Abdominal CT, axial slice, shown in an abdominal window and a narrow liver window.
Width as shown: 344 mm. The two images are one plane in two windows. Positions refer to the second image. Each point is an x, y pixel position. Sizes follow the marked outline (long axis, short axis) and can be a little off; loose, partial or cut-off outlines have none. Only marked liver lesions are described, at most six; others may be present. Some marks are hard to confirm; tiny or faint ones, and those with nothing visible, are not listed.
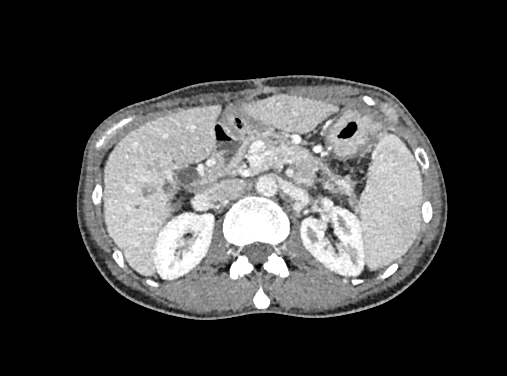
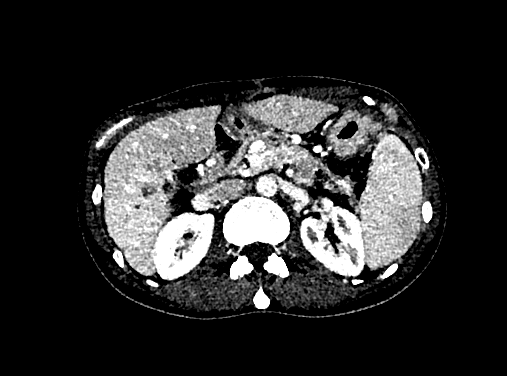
On this image: One marked liver lesion appears as two separate parts on this slice. (1a) Hypoattenuating part, in the right liver lobe, at (148, 190). (1b) 8 mm hypoattenuating part in the right lobe, at (167, 187). Part 1a's attenuation is about 110 HU; the adjacent liver is about 160 HU.